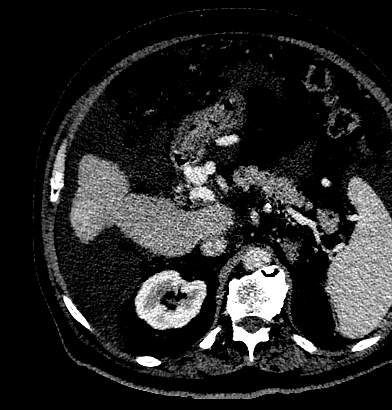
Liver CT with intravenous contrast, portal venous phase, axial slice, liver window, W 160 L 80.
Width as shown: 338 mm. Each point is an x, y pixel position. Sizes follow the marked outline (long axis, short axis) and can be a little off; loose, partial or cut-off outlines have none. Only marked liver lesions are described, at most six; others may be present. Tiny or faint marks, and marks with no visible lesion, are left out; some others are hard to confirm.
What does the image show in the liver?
This slice shows a faintly hyperattenuating lesion in the right hepatic lobe.
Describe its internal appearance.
It is hyperattenuating to the liver parenchyma by about 15 HU (95 versus 80 HU).
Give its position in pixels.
It lies at (84, 219).